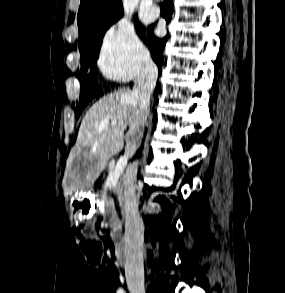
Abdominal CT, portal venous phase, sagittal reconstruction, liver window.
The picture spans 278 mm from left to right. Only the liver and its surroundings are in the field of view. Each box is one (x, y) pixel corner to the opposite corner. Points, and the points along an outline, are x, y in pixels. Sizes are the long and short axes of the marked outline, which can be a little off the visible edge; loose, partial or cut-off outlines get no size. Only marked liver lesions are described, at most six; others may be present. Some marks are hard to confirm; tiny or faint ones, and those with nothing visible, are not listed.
- Findings: This plane shows an oval hypoattenuating mass mostly in the left hepatic lobe, about 38 by 27 mm.
- Appearance: Its attenuation is about 85 HU; the adjacent liver is about 105 HU.
- Position: Its edge follows 79,145 89,145 91,147 91,153 95,156 97,160 96,171 92,171 91,173 88,173 83,181 76,181 74,176 72,175 70,169 70,164 73,152 76,149 76,147 78,147.
- Impression: Oval hypoattenuating mass mostly in the left hepatic lobe, 3.8 cm on this plane.